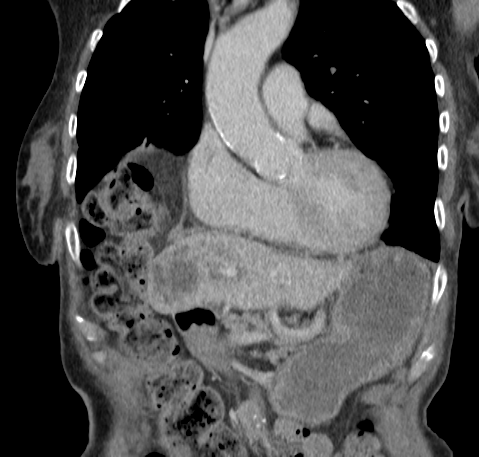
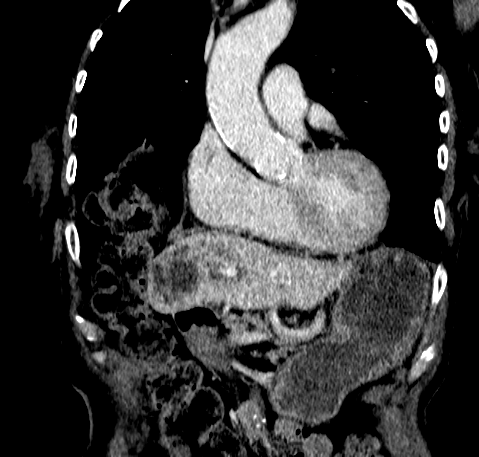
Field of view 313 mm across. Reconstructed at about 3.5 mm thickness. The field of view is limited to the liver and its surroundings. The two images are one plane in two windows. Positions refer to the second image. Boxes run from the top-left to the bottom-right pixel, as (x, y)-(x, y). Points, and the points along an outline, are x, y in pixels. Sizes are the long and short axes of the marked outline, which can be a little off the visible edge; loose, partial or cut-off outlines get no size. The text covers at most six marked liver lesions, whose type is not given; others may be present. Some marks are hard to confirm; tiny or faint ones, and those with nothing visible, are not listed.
Portal venous liver CT, coronal reformat, shown in an abdominal window and a narrow liver window.
Findings: There is a hypoattenuating mass in the liver. It measures about 60 HU against about 90 HU in the liver around it. It is partially enhancing, ranging from about 30 to 100 HU. Location on the image: (179, 274).
Summary: Hypoattenuating mass in the liver.